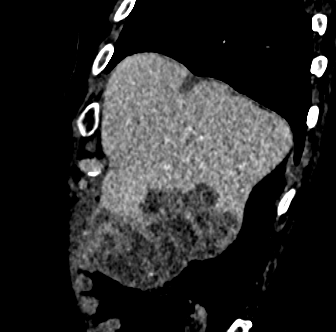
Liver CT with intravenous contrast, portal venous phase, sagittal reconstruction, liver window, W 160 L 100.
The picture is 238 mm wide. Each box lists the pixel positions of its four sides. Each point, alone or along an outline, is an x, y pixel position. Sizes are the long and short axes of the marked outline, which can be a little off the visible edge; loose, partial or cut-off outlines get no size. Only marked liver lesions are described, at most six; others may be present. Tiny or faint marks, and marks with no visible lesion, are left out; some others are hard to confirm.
FINDINGS: There is a lobulated hypoattenuating lesion in the right lobe, subcapsular, measuring about 11.6 x 6.7 cm overall. Its attenuation is about 60 HU; the adjacent liver is about 110 HU. It may consist of adjoining lesions. Location on the image: left=77, top=184, right=239, bottom=286.
Conclusion: Lobulated hypoattenuating lesion in the right lobe, 11.6 cm on this plane.